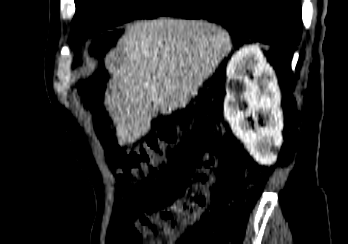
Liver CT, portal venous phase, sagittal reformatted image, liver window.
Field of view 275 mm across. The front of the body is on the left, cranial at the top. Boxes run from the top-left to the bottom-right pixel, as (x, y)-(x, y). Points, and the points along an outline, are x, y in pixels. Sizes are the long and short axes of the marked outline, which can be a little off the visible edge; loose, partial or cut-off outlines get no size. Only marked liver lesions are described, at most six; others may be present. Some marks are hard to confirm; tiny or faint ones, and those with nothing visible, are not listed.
Rounded hypoattenuating lesion in the right liver lobe, about 1.6 x 1.4 cm. It measures about 75 HU against about 100 HU in the liver around it. Location on the image: (109, 51)-(126, 66).